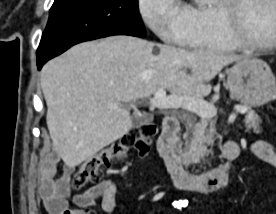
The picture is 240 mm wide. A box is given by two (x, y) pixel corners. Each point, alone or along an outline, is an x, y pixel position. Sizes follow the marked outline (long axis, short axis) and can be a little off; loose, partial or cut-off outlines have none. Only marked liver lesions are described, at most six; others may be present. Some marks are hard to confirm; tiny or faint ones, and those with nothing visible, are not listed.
CT of the upper abdomen with intravenous contrast, portal venous phase, coronal reformatted image, soft-tissue window.
There is a hypoattenuating lesion in the liver, measuring about 9 mm. Its edge follows (155, 45) (158, 46) (160, 49) (159, 53) (156, 55) (152, 53) (152, 48).